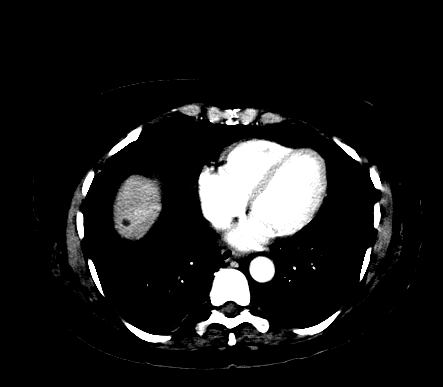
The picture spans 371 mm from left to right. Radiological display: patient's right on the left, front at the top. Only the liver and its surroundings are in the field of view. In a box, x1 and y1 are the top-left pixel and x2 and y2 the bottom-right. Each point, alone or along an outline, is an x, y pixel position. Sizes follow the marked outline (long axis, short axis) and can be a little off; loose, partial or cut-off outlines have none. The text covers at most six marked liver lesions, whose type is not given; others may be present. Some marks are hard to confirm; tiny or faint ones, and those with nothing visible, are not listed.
CT of the liver, axial slice, liver window.
FINDINGS: Hypoattenuating lesion in the right lobe, about 0.5 cm. It is too small to characterize. Outline: 124,220 127,220 128,224 126,225 124,224 123,223.
Conclusion: Hypoattenuating lesion, 5 mm, in the right lobe.